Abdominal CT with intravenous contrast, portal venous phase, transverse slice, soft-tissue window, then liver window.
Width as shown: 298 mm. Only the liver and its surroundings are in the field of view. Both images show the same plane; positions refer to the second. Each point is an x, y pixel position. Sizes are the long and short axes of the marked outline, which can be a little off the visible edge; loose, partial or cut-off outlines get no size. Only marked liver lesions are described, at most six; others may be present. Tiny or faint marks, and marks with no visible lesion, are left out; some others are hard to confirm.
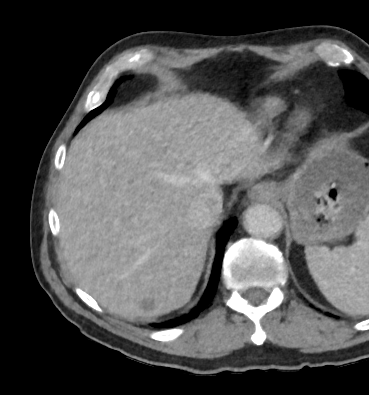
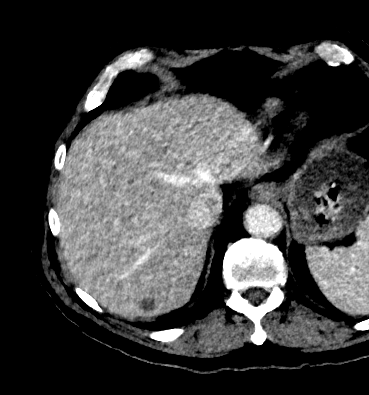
Description: Round hypoattenuating focal lesion in the right liver lobe, toward the back, about 12 x 12 mm. It is hypoattenuating to the liver parenchyma by about 40 HU (40 versus 80 HU). It lies at (147, 304).
Conclusion: Round hypoattenuating focal lesion, 1.2 cm, in the right liver lobe.